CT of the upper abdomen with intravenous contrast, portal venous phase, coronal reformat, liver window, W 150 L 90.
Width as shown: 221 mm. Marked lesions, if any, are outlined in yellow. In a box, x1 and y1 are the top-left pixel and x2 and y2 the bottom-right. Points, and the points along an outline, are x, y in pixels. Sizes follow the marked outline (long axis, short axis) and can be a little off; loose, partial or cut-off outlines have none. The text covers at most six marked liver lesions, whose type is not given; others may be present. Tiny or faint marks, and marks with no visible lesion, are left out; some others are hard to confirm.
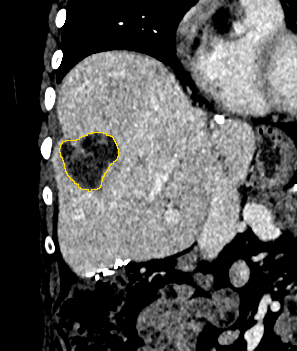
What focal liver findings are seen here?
There is a hypoattenuating lesion in the right lobe, measuring about 44 by 39 mm.
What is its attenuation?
It is hypoattenuating to the liver parenchyma by about 75 HU (35 versus 110 HU). It enhances only in part, measuring from about 20 to 70 HU. Its margin is well defined.